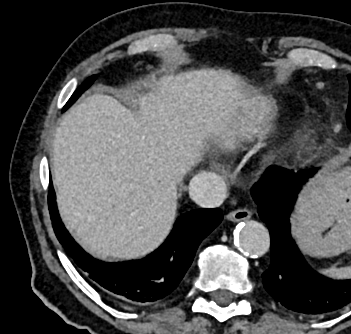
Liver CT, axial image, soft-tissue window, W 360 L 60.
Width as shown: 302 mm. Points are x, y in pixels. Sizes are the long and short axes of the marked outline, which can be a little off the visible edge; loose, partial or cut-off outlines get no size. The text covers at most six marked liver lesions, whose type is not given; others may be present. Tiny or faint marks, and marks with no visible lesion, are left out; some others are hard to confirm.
On this image: This slice shows a round heterogeneous lesion in the left lobe. This slice passes near its upper end. It lies at (243, 123).
Impression: Round heterogeneous lesion in the left lobe on this slice.